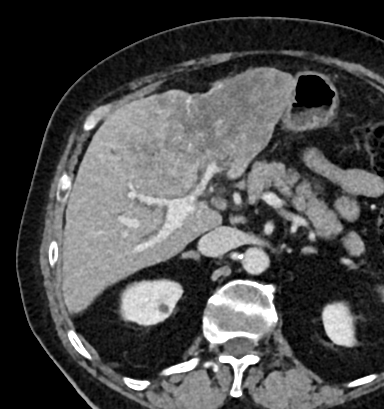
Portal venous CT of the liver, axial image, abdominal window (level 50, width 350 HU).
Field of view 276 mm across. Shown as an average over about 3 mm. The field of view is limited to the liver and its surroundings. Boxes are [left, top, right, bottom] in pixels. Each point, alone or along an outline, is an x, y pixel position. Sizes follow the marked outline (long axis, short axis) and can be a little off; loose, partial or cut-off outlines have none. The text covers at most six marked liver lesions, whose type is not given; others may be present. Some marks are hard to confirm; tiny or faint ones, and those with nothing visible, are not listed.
There is a large hypoattenuating lesion mostly in the left hepatic lobe, subcapsular. Its attenuation is about 60 HU; the adjacent liver is about 90 HU. It is partially enhancing, ranging from about 35 to 90 HU. It may consist of adjoining lesions. Position: (238, 114).